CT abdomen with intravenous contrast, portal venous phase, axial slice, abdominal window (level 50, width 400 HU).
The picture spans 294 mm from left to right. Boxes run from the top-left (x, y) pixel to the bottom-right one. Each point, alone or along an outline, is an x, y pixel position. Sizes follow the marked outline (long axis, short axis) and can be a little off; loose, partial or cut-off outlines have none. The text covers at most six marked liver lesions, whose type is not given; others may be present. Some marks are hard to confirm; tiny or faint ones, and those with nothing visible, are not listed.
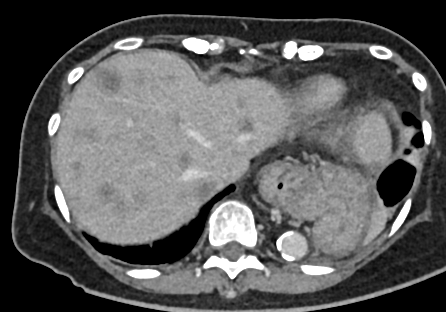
Description: At least nine marked liver lesions are seen on this slice. (1) Hypoattenuating lesion in the right hepatic lobe, at (121, 203). This slice passes near its upper end. (2) 20 x 16 mm hypoattenuating, poorly enhancing lesion mainly in the right lobe, outline 101,67 113,69 119,74 122,80 119,90 109,93 103,91 97,86 94,80 94,73. (3) Hypoattenuating, poorly enhancing lesion, 16 x 13 mm, in the liver, subcapsular, outline 202,180 210,181 215,184 215,191 213,194 203,200 196,197 193,193 194,186. (4) Rounded hypoattenuating, poorly enhancing lesion, 11 x 11 mm, in the liver, outline 244,117 250,118 253,122 253,129 249,132 242,132 239,129 238,123. (5) Hypoattenuating lesion in the right hepatic lobe, at (91, 135). (6) Hypoattenuating lesion, in the liver, at (141, 78). It is larger on the slices below. Lesion 1 measures about 70 HU against about 95 HU in the liver around it.
Conclusion: Multiple liver lesions. All are hypoattenuating to the liver.